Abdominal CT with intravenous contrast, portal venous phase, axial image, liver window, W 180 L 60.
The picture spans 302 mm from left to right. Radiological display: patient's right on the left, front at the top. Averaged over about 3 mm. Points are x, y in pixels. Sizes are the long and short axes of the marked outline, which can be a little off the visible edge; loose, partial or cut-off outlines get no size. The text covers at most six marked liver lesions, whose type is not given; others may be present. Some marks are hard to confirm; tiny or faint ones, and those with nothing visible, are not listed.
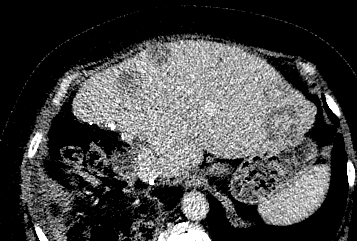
On this image: This slice shows at least three marked liver lesions. (1) 35 by 34 mm round hypoattenuating lesion in the liver, at (280, 125). (2) 24 by 22 mm hypoattenuating focal lesion in the liver, at (129, 82). (3) 20 by 19 mm rounded poorly enhancing, hypoattenuating focal lesion in the liver, at (159, 53). Lesion 1 is hypoattenuating to the liver parenchyma by about 20 HU (60 versus 80 HU).
Summary: Multiple liver lesions, up to 3.5 cm here. All are hypoattenuating to the liver.